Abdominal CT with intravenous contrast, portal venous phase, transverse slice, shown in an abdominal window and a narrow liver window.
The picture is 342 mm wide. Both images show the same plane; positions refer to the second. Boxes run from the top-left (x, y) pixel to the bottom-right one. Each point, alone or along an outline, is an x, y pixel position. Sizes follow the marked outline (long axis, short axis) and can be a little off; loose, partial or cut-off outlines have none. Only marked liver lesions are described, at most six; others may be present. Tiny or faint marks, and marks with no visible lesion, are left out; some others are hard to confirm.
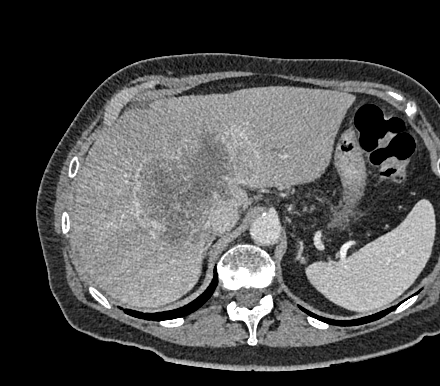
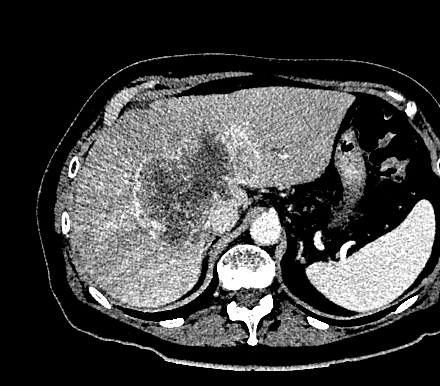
A lobulated hypoattenuating lesion is seen in the liver; it measures about 102 by 65 mm overall on this slice. It measures about 45 HU against about 85 HU in the liver around it. It is partially enhancing, ranging from about 15 to 95 HU. It could be a cluster of lesions or two adjacent lesions that have merged. Position: (136, 131) to (257, 248).